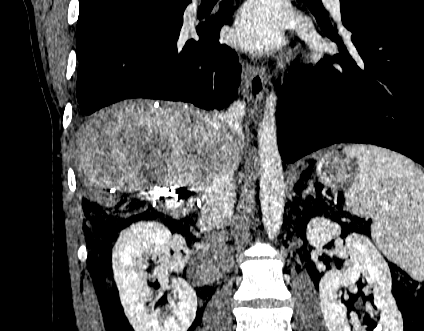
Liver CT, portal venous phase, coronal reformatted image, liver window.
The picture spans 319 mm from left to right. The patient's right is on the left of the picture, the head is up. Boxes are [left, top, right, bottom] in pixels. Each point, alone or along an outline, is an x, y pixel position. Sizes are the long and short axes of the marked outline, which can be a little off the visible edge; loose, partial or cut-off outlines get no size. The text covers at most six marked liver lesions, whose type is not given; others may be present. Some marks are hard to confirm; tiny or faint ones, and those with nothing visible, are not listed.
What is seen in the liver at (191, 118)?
Hypoattenuating focal lesion in the right hepatic lobe.
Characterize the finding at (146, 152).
Hypoattenuating lesion in the right lobe. Its attenuation is about 65 HU; the adjacent liver is about 85 HU.
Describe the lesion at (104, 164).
Mildly hypoattenuating mass in the right hepatic lobe. It measures about 65 HU against about 75 HU in the liver around it.